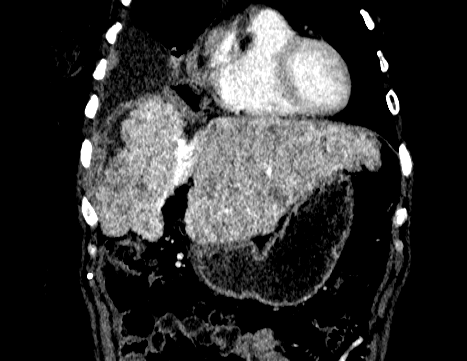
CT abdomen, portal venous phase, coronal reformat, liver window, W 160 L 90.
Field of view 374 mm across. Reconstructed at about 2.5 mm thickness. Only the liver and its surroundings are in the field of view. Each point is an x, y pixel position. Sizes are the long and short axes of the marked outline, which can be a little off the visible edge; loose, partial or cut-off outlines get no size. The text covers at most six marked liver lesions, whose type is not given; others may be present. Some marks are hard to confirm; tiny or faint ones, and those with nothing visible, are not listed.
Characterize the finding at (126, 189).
Mass lesion with heterogeneous enhancement mostly in the right hepatic lobe. Only its margin lies in this plane.
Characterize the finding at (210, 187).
Hypoattenuating focal lesion in the left hepatic lobe. It measures about 85 HU against about 110 HU in the liver around it.
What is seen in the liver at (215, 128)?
Hypoattenuating lesion in the left liver lobe. It is hypoattenuating to the liver parenchyma by about 20 HU (90 versus 110 HU).